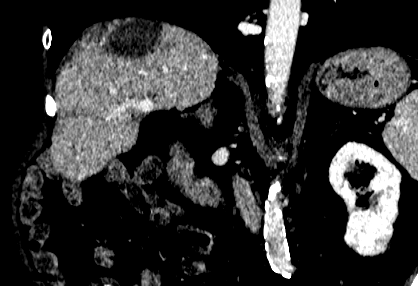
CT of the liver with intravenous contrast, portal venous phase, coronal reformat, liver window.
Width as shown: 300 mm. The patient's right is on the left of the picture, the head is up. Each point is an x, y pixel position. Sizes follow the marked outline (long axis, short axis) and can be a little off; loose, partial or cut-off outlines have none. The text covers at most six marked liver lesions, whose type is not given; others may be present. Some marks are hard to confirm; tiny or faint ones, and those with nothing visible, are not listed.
A poorly enhancing, hypoattenuating lesion is seen in the right lobe; it measures about 54 x 30 mm on this plane. It is hypoattenuating to the liver parenchyma by about 65 HU (45 versus 110 HU).